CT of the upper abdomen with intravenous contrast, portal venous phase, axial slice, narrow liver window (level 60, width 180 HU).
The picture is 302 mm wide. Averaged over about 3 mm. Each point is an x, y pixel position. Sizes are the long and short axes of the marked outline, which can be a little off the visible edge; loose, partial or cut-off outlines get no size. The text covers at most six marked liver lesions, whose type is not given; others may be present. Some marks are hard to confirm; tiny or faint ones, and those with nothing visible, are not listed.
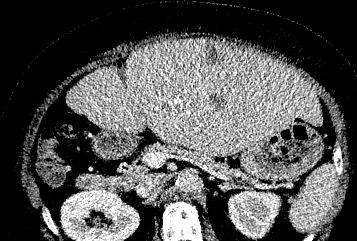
Two focal liver lesions are marked on this slice. (1) Hypoattenuating, poorly enhancing focal lesion, in the liver, at (212, 56). (2) Hypoattenuating, poorly enhancing focal lesion, 1.5 x 1.2 cm, in the liver, at (217, 101). Lesion 1 measures about 55 HU against about 90 HU in the liver around it.